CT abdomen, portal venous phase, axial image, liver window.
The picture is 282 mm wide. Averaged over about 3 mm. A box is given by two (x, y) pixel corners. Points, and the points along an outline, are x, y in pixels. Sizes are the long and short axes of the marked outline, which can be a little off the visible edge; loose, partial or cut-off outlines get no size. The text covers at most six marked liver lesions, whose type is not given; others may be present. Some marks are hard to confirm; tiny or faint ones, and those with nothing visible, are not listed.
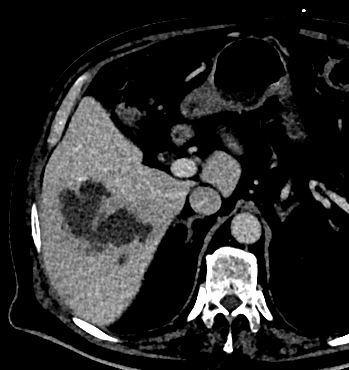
FINDINGS: This slice shows two marked areas that join into one lesion outside it. (1a) 8.2 x 5.6 cm hypoattenuating part in the right hepatic lobe, within (58, 180)-(152, 254). (1b) Hypoattenuating part, 1.0 x 0.6 cm, in the right hepatic lobe, posteriorly, within (118, 253)-(125, 264). Part 1a is hypoattenuating to the liver parenchyma by about 60 HU (35 versus 95 HU). It enhances only in part, measuring from about 20 to 80 HU.